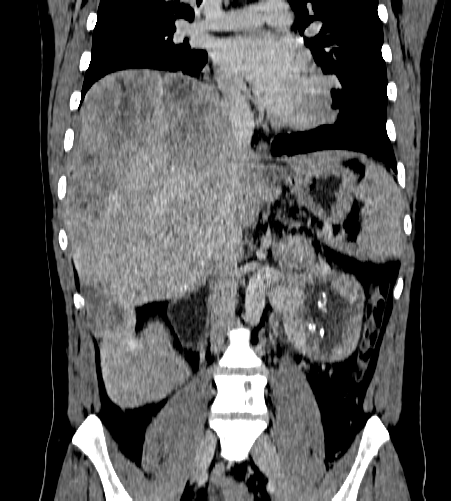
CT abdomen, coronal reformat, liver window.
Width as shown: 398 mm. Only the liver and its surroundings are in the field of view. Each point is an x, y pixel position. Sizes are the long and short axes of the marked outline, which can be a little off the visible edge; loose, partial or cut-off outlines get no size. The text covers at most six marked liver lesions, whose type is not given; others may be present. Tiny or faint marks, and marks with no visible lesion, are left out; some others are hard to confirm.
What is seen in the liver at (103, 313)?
Hypoattenuating lesion in the right liver lobe, about 54 by 36 mm. It measures about 60 HU against about 85 HU in the liver around it.
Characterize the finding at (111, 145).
Large slightly hypoattenuating mass mainly in the right lobe, subcapsular. It is hypoattenuating to the liver parenchyma by about 10 HU (70 versus 80 HU). It could be a cluster of lesions or two adjacent lesions that have merged.